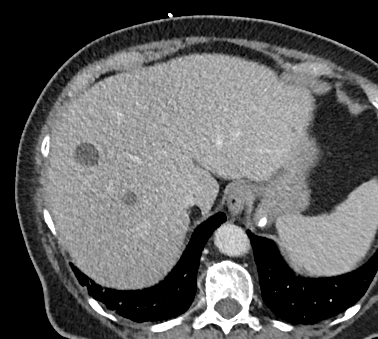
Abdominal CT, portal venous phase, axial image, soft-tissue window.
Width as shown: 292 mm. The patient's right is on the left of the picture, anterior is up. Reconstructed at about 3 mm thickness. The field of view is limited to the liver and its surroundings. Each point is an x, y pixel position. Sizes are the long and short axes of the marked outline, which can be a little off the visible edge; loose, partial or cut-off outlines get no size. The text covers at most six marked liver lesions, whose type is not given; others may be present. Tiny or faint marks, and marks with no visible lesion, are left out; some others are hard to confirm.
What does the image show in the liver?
This slice shows three marked liver lesions. (1) 2.0 x 1.7 cm rounded hypoattenuating lesion in the right hepatic lobe, at (86, 154). (2) 1.1 x 1.0 cm round hypoattenuating focal lesion in the right hepatic lobe, at (130, 199). (3) 0.4 cm hypoattenuating lesion in the left lobe, at (293, 129). Lesion 3 is too small to characterize.
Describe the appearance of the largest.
Lesion 1 is hypoattenuating to the liver parenchyma by about 80 HU (10 versus 90 HU). Its margin is well defined.